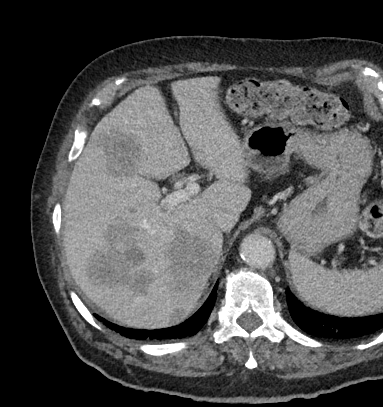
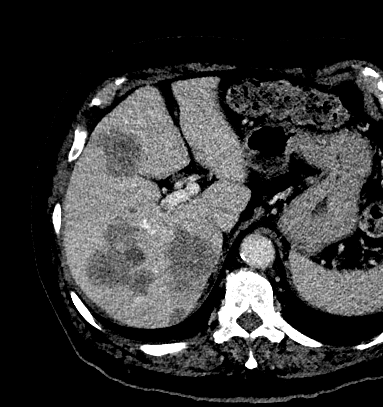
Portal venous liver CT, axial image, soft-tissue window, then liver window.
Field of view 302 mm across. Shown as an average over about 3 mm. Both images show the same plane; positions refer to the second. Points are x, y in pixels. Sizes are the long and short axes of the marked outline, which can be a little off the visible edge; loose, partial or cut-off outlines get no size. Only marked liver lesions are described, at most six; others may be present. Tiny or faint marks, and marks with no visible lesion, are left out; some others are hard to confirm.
Findings: There are five marked areas on this slice; they are parts of three liver lesions. (1a) Hypoattenuating part, 64 by 49 mm, in the right lobe, at (117, 264). (1b) 56 by 43 mm hypoattenuating part mostly in the right hepatic lobe, at (190, 258). (2) 42 by 35 mm poorly enhancing, hypoattenuating lesion in the right lobe, anteriorly, at (122, 151). (1c) Poorly enhancing, hypoattenuating part, 12 by 9 mm, in the right lobe, posteriorly, subcapsular, at (177, 315). (3) Hypoattenuating lesion in the right hepatic lobe, at (132, 210). Part 1a measures about 60 HU against about 100 HU in the liver around it.
Conclusion: Multiple liver lesions in the right lobe, up to 6.4 cm here. All are hypoattenuating to the liver.